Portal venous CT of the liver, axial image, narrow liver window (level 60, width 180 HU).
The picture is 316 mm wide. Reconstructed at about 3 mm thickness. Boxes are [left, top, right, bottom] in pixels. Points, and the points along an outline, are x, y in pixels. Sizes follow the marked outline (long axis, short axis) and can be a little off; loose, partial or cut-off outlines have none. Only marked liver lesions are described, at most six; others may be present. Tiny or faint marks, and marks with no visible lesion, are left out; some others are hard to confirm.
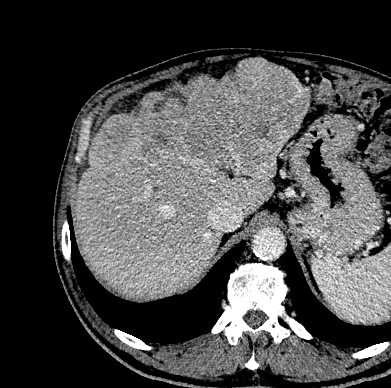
This slice shows a large nearly isoattenuating lesion mostly in the left hepatic lobe. Its attenuation is about 65 HU; the adjacent liver is about 70 HU. Position: (226, 120).